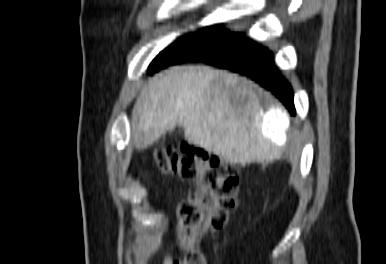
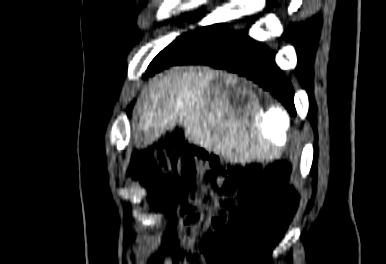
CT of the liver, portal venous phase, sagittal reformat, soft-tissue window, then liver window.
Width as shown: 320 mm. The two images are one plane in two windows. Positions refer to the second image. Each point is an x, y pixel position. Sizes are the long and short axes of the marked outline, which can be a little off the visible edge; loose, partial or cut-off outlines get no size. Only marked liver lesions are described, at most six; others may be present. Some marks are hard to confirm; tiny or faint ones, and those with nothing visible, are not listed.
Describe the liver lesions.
Large lobulated heterogeneous mass in the right liver lobe, subcapsular.
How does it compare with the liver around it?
Its outline is notched, as when neighboring lesions touch. It contains markedly hyperattenuating material (over 300 HU).
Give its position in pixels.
It lies at (266, 115).